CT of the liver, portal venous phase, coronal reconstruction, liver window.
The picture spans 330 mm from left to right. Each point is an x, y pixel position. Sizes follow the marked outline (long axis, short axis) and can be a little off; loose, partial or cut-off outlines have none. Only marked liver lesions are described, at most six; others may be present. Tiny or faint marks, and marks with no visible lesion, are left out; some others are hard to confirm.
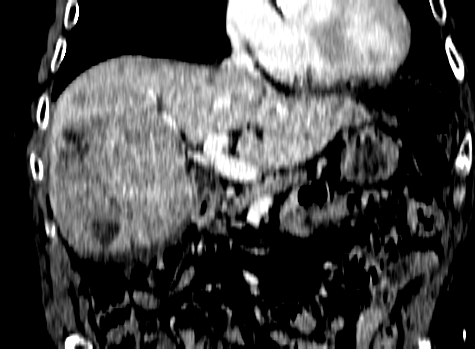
- Findings: At least two marked liver lesions are seen on this plane. (1) Large mildly hypoattenuating mass, mainly in the right lobe, subcapsular, at (118, 190). (2) 8 by 5 mm hypoattenuating lesion in the left liver lobe, at (212, 76). Lesion 2 is too small to characterize.
- Appearance: Lesion 1 measures about 85 HU against about 100 HU in the liver around it. It enhances only in part, measuring from about 35 to 110 HU.
- Impression: Multiple liver lesions in both lobes.